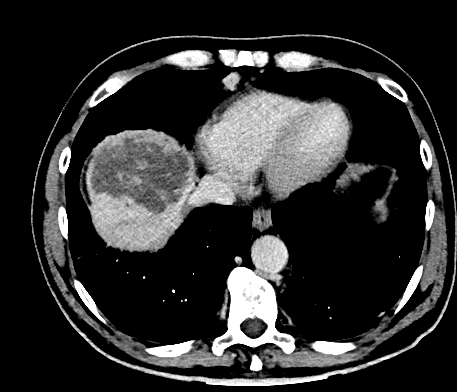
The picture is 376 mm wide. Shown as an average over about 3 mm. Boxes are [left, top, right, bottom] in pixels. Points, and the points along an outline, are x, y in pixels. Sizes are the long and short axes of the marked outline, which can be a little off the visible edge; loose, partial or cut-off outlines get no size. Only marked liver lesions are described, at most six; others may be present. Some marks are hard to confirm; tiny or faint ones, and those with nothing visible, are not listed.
Portal venous abdominal CT, transverse slice, liver window.
{"findings": "This slice shows a large poorly enhancing, hypoattenuating lesion mainly in the right lobe, abutting the liver capsule. It is larger on the slices below.", "appearance": "It is hypoattenuating to the liver parenchyma by about 45 HU (45 versus 90 HU).", "position": "(128, 167).", "impression": "Large poorly enhancing, hypoattenuating lesion mainly in the right lobe."}